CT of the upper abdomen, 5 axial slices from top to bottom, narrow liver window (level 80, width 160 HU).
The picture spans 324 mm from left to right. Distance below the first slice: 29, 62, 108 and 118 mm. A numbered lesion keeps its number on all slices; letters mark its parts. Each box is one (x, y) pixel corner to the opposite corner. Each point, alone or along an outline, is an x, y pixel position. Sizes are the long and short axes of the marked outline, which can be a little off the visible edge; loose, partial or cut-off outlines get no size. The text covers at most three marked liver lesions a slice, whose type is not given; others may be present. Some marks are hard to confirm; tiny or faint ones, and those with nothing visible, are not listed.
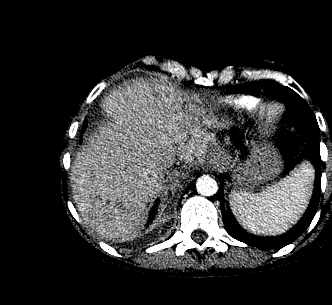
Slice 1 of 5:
(1) This slice shows a hypoattenuating lesion in the right liver lobe, about 3 mm. At this size it is too small to characterize. It lies within (148, 174) to (151, 176).
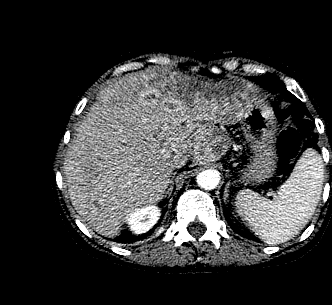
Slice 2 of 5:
One marked liver lesion appears as three separate parts on this slice. (2a) Large lobulated hypoattenuating part in the left lobe, at (185, 88). (2b) Hypoattenuating part in the liver, at (151, 96). (2c) Hypoattenuating part in the left hepatic lobe, at (171, 106). Part 2a's attenuation is about 55 HU; the adjacent liver is about 80 HU. It could be a cluster of lesions or two adjacent lesions that have merged.
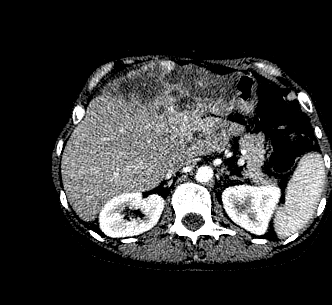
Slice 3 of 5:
This slice shows two marked liver lesions. (2) Lobulated hypoattenuating lesion mostly in the left hepatic lobe, 119 x 41 mm overall, within (108, 67) to (229, 111). (3) Hypoattenuating focal lesion, in the liver, at (201, 137). Lesion 2's attenuation is about 50 HU; the adjacent liver is about 85 HU. It may consist of adjoining lesions.
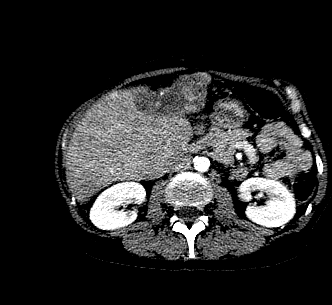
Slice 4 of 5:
Two marked liver lesions are seen on this slice. (4) Hypoattenuating mass in the liver, at (158, 102). (5) Lobulated nearly isoattenuating lesion in the left lobe, at (192, 87). Lesion 4's attenuation is about 55 HU; the adjacent liver is about 85 HU.
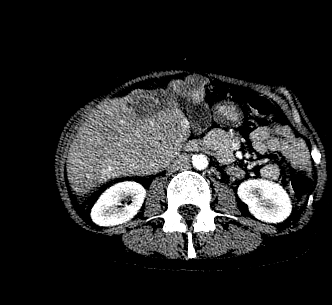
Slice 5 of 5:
(4) Hypoattenuating lesion in the liver, abutting the liver capsule, about 45 x 28 mm. It is hypoattenuating to the liver parenchyma by about 25 HU (55 versus 80 HU). It lies within (127, 89) to (172, 118).
Conclusion: Five marked liver lesions are seen on these slices in both lobes.